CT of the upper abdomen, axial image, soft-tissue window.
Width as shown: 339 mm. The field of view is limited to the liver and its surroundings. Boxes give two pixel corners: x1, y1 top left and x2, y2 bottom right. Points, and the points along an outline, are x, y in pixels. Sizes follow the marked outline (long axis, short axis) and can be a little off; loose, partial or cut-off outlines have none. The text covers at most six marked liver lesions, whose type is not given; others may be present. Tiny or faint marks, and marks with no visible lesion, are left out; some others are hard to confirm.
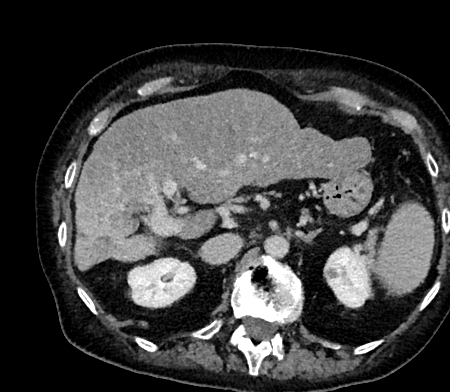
FINDINGS: This slice shows two marked liver lesions. (1) 1.5 x 1.0 cm focal lesion in the right hepatic lobe, outline 103,237 108,237 111,241 111,245 100,253 94,249 94,246. (2) Hypoattenuating lesion, 0.4 cm, in the right liver lobe, within x1=81 y1=234 x2=85 y2=237. At this size, lesion 2 is too small to characterize.
Summary: Multiple liver lesions in the right lobe, up to 1.5 cm here.